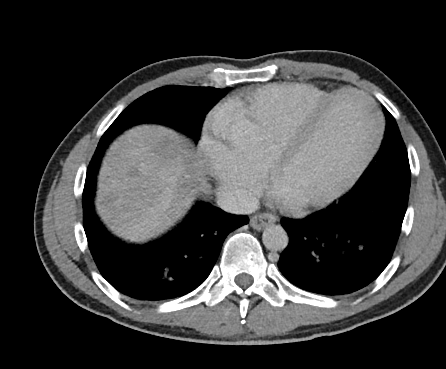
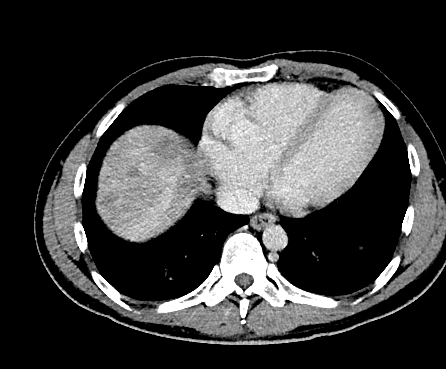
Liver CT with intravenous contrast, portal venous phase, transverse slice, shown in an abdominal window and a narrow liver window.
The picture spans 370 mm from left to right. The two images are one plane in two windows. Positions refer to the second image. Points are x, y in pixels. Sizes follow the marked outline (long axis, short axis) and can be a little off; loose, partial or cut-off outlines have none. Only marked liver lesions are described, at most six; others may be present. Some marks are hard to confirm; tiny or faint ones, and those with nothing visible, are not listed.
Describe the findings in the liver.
A mass lesion is seen mostly in the right hepatic lobe; it measures about 9.4 x 6.3 cm on this slice.